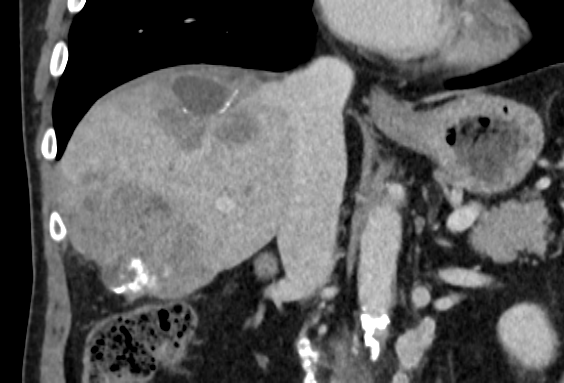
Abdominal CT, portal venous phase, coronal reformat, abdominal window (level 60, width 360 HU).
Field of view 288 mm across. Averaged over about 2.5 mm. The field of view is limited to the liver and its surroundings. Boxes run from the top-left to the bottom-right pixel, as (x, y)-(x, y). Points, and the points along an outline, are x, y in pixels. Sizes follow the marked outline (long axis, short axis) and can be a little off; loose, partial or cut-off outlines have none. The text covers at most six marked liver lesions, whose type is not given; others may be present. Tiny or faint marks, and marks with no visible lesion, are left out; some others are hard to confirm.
{"findings": "At least two marked liver lesions are seen on this plane. (1) Large hypoattenuating lesion in the right hepatic lobe, subcapsular, at (132, 231). (2) Large hypoattenuating lesion, in the right lobe, at (197, 103).", "appearance": "Lesion 1's attenuation is about 70 HU; the adjacent liver is about 100 HU. Its attenuation is heterogeneous, from about 45 to 100 HU.", "impression": "Multiple liver lesions in the right lobe."}